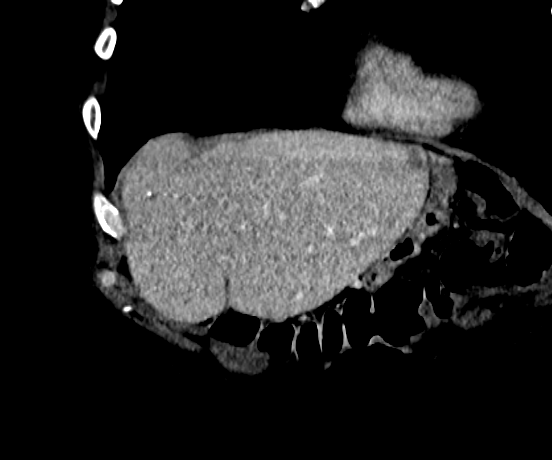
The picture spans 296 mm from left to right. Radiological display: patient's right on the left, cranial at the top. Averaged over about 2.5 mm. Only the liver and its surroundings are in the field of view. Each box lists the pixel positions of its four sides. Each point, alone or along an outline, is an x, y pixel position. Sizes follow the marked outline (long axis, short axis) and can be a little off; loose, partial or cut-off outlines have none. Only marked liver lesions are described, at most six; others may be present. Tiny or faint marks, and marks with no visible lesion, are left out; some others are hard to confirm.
CT of the liver, coronal reconstruction, liver window, W 150 L 90.
- Findings: Hypoattenuating lesion in the left lobe, about 1.1 x 0.9 cm.
- Appearance: Its attenuation is about 70 HU; the adjacent liver is about 95 HU.
- Position: left=408, top=151, right=423, bottom=168.
- Impression: Hypoattenuating lesion in the left lobe, up to 1.1 cm here.